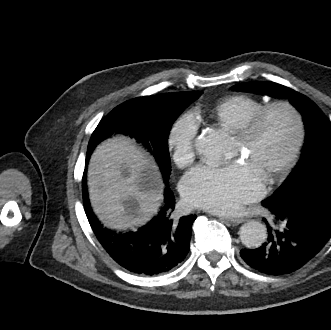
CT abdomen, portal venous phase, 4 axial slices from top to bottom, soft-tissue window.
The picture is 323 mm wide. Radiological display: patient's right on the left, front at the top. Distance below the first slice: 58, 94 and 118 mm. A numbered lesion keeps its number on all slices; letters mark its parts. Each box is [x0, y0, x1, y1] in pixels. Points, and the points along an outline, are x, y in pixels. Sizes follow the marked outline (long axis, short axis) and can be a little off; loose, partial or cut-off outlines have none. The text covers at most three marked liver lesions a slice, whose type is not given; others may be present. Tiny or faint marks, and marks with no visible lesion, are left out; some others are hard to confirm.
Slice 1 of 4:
This slice shows three marked areas, which belong to two liver lesions. (1a) Hypoattenuating part, 32 x 25 mm, mostly in the right hepatic lobe, subcapsular, within [135, 161, 160, 193]. (2) 23 x 19 mm rounded hypoattenuating lesion in the right hepatic lobe, within [122, 196, 141, 217]. (1b) 14 x 12 mm hypoattenuating part in the right hepatic lobe, within [120, 164, 131, 177]. Part 1a's attenuation is about 25 HU; the adjacent liver is about 75 HU.
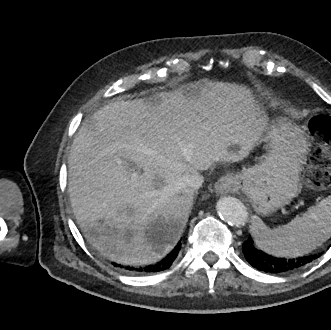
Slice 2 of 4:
This slice shows seven marked areas, which belong to six liver lesions. (3a) Poorly enhancing, hypoattenuating part, 96 x 39 mm overall, mostly in the right hepatic lobe, within [87, 214, 183, 256]. (4) Poorly enhancing, hypoattenuating lesion, in the left lobe, abutting the liver capsule, at (195, 90). It is larger on the slices below. (5) Round poorly enhancing, hypoattenuating lesion, 15 x 14 mm, in the right liver lobe, within [152, 174, 165, 189]. Part 3a is hypoattenuating to the liver parenchyma by about 45 HU (35 versus 80 HU). It may consist of adjoining lesions.
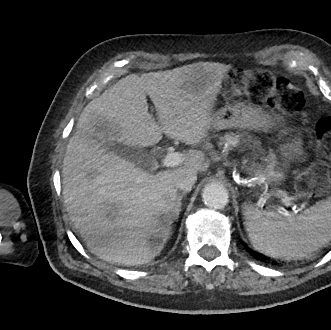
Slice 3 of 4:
This slice shows six marked areas, which belong to four liver lesions. (4) 38 x 28 mm oval hypoattenuating lesion in the left liver lobe, within [181, 65, 217, 95]. (6) Hypoattenuating, poorly enhancing lesion, 33 x 26 mm, in the right hepatic lobe, within [89, 115, 121, 142]. (3a) 42 x 18 mm poorly enhancing, hypoattenuating part mainly in the right lobe, subcapsular, within [146, 211, 175, 249]. Lesion 4 is hypoattenuating to the liver parenchyma by about 25 HU (40 versus 65 HU).
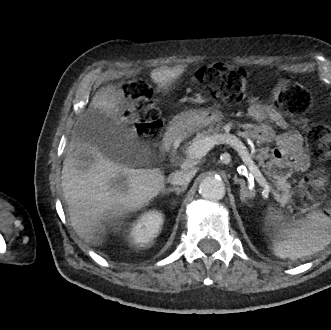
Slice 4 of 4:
This slice shows two marked liver lesions. (7) Poorly enhancing, hypoattenuating lesion, 28 x 26 mm, in the right hepatic lobe, within [69, 145, 97, 170]. (8) 24 x 23 mm rounded hypoattenuating, poorly enhancing focal lesion in the right lobe, within [107, 172, 129, 195]. Lesion 7 measures about 40 HU against about 80 HU in the liver around it.
IMPRESSION: The scan holds more than 15 marked liver lesions in both lobes. The largest has a longest axial diameter of 97 mm over all slices, spans 94 mm from top to bottom and holds about 140 mL.